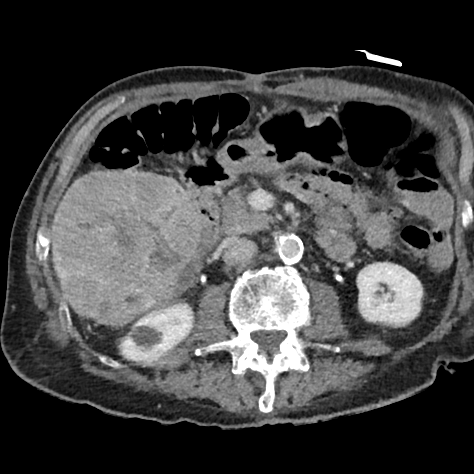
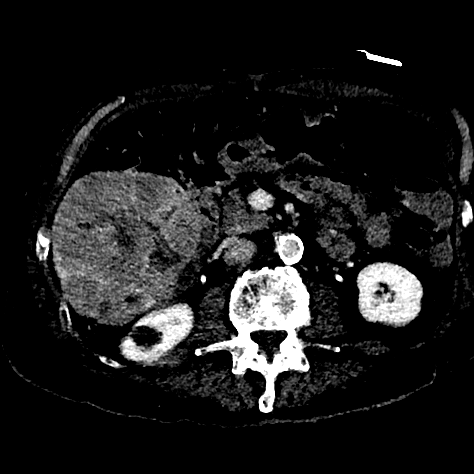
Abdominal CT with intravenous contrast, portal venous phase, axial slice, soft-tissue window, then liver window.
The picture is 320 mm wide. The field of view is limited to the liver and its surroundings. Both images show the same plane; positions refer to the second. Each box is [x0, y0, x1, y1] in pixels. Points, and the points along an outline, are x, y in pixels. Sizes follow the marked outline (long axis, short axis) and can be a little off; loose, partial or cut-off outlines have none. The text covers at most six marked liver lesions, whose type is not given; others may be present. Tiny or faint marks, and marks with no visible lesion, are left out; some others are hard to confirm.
Description: This slice shows a round mass lesion mostly in the right hepatic lobe, abutting the liver capsule, about 107 by 92 mm. It enhances unevenly, from about 55 to 110 HU. Outline: 106,171 145,171 163,178 181,195 187,208 189,222 193,228 191,248 183,257 181,269 173,284 164,295 141,314 121,323 100,322 88,317 79,310 65,292 65,284 57,257 56,220 63,201 69,192 81,181.
Impression: Round mass lesion, 10.7 cm, mostly in the right hepatic lobe.